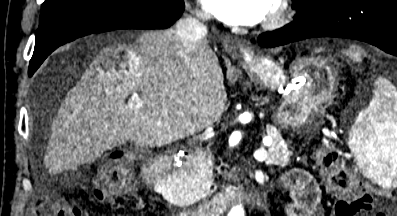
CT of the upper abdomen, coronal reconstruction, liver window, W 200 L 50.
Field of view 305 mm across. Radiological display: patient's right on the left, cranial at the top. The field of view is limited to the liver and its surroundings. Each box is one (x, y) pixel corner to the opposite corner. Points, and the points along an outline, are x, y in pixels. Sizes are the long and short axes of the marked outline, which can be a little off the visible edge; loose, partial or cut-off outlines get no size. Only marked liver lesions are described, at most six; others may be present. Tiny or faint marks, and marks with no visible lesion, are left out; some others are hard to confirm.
On this image: There is a heterogeneous mass in the right hepatic lobe. Its attenuation is heterogeneous, from about 20 to 95 HU. It may consist of adjoining lesions. Position: (111, 68).
Impression: Heterogeneous mass in the right hepatic lobe on this plane.